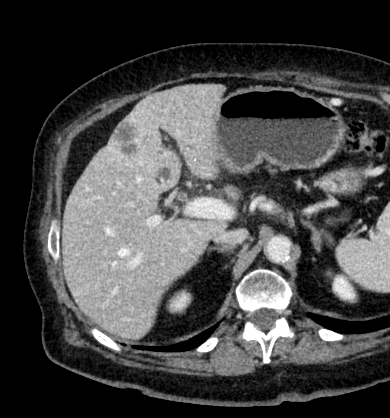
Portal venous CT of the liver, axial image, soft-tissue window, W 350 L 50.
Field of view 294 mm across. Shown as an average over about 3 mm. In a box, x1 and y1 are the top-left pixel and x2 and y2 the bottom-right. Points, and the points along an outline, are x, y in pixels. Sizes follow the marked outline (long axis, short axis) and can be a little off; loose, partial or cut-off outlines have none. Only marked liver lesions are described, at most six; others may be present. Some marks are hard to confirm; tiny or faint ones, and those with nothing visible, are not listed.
- Findings: Two focal liver lesions are marked on this slice. (1) 2.4 x 1.6 cm oval hypoattenuating, poorly enhancing lesion in the right lobe, anteriorly, outline 122,124 131,125 134,128 136,134 134,139 136,151 130,155 121,150 120,144 115,137 117,129. (2) 1.3 x 1.0 cm oval hypoattenuating focal lesion in the right liver lobe, outline 165,167 169,169 170,175 166,180 162,180 159,182 156,179 158,171 161,168.
- Appearance: Lesion 1 is hypoattenuating to the liver parenchyma by about 70 HU (55 versus 125 HU).
- Impression: Two liver lesions in the right lobe, the largest 2.4 cm on this slice.